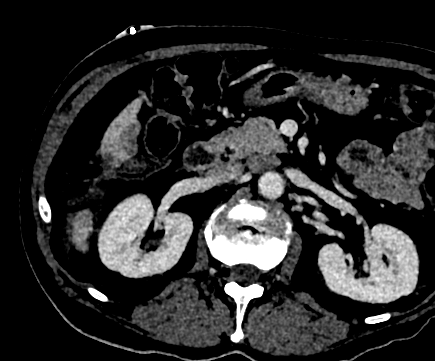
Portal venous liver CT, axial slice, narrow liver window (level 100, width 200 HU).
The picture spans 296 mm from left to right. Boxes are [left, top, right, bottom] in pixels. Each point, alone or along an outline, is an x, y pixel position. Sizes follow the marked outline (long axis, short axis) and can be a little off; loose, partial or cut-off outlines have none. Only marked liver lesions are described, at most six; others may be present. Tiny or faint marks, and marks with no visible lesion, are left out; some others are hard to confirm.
Findings: This slice shows two marked areas that join into one lesion outside it. (1a) Part in the right lobe, at (127, 147). This slice passes near its lower end. (1b) Part in the right hepatic lobe, at (83, 220). This slice passes near its lower end. Part 1a's outline is notched, as when neighboring lesions touch.